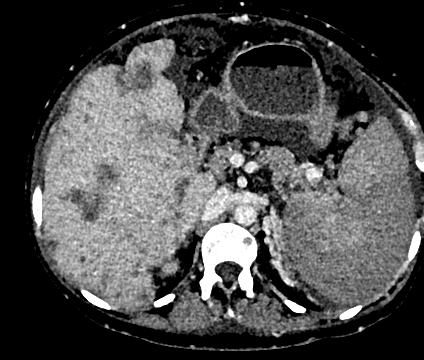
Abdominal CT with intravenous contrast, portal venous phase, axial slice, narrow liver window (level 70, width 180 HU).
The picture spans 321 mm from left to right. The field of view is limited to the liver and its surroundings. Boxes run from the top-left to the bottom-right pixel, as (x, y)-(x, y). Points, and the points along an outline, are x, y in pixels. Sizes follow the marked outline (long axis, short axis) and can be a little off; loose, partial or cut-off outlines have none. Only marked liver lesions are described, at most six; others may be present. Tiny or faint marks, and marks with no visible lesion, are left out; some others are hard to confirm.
FINDINGS: This slice shows at least six marked areas, which belong to at least five liver lesions. (1a) Poorly enhancing, hypoattenuating part, in the right hepatic lobe, at (91, 203). It is larger on the slices above. (1b) Hypoattenuating, poorly enhancing part, in the liver, at (137, 79). This slice passes near its lower end. (2) Lobulated hypoattenuating lesion in the liver, at (149, 129). (3) 15 by 10 mm ovoid hypoattenuating, poorly enhancing lesion in the liver, outline (183, 179) (186, 179) (188, 181) (188, 187) (185, 195) (182, 197) (178, 197) (175, 193) (175, 186). (4) Hypoattenuating lesion, in the right hepatic lobe, posteriorly, at (50, 244). (5) Hypoattenuating lesion, in the right hepatic lobe, posteriorly, at (142, 295). Part 1a's attenuation is about 55 HU; the adjacent liver is about 100 HU. It may consist of adjoining lesions.
Impression: Multiple liver lesions. All are hypoattenuating to the liver.